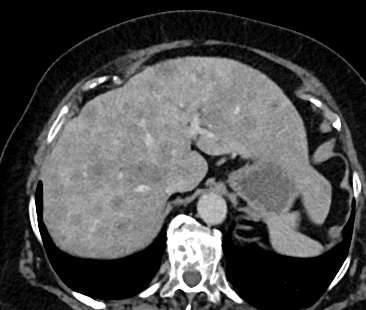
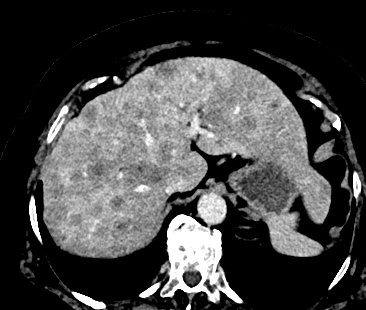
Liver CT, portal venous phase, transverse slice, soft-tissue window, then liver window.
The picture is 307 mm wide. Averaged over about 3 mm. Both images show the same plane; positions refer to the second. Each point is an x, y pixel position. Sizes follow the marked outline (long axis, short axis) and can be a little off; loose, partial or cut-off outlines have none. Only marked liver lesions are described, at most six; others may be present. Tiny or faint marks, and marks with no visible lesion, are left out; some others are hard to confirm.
There are at least ten marked areas on this slice; they are parts of at least five liver lesions. (1a) Large part, in the liver, at (146, 116). (1b) Large part, in the left hepatic lobe, subcapsular, at (242, 101). (1c) Lobulated slightly hypoattenuating part mostly in the right hepatic lobe, at (137, 223). (2) 2.0 x 1.5 cm oval hypoattenuating focal lesion in the left hepatic lobe, subcapsular, at (165, 70). (3) Hypoattenuating focal lesion, in the right hepatic lobe, at (95, 168). (4) Faintly hypoattenuating focal lesion in the right hepatic lobe, at (53, 177).